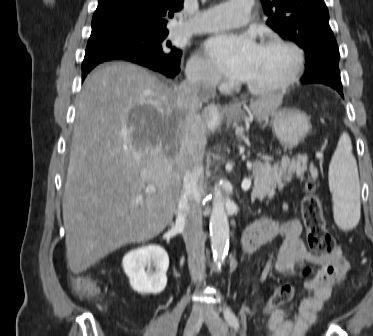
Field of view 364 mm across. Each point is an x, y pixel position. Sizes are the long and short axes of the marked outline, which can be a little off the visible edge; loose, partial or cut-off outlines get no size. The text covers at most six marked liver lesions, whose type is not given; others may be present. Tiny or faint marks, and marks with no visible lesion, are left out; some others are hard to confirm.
CT of the upper abdomen, coronal reformatted image, abdominal window (level 50, width 400 HU).
FINDINGS: One marked liver lesion appears as two separate parts on this plane. (1a) Large hypoattenuating part in the liver, at (161, 124). (1b) Hyperattenuating part in the liver, at (213, 117). Part 1a is hypoattenuating to the liver parenchyma by about 50 HU (40 versus 90 HU). It is heterogeneous, ranging from about 25 to 85 HU. It could be a cluster of lesions or two adjacent lesions that have merged.